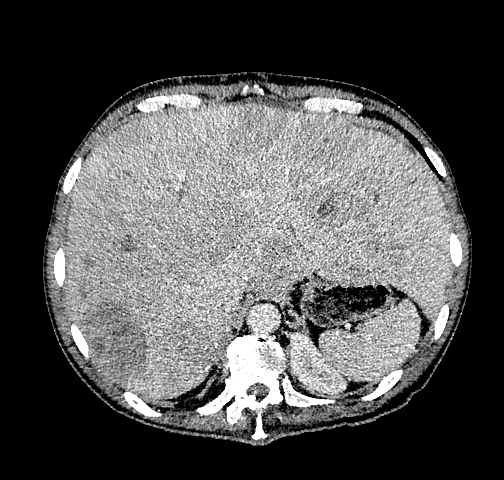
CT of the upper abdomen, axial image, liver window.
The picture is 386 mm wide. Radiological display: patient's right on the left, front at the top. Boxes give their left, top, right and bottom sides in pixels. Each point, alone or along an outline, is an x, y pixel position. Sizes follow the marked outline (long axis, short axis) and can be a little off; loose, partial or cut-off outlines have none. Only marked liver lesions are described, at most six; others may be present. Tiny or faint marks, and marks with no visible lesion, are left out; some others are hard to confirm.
On this image: This slice shows at least four marked liver lesions. (1) 5.8 x 4.1 cm ovoid hypoattenuating mass in the right liver lobe, posteriorly, outline (103, 299) (109, 299) (126, 305) (143, 330) (146, 336) (147, 349) (145, 358) (140, 365) (125, 368) (112, 367) (102, 356) (97, 354) (93, 350) (90, 343) (89, 334) (83, 327) (82, 323) (87, 313). (2) Large lobulated slightly hypoattenuating mass lesion in the left hepatic lobe, at (328, 207). (3) Mildly hypoattenuating lesion, in the left lobe, at (296, 179). (4) 1.3 x 1.1 cm hypoattenuating lesion in the right lobe, outline (126, 235) (129, 235) (134, 242) (134, 248) (130, 251) (126, 251) (121, 247) (121, 240). Lesion 1's attenuation is about 45 HU; the adjacent liver is about 65 HU.
Conclusion: Multiple liver lesions in both lobes. All are hypoattenuating to the liver.